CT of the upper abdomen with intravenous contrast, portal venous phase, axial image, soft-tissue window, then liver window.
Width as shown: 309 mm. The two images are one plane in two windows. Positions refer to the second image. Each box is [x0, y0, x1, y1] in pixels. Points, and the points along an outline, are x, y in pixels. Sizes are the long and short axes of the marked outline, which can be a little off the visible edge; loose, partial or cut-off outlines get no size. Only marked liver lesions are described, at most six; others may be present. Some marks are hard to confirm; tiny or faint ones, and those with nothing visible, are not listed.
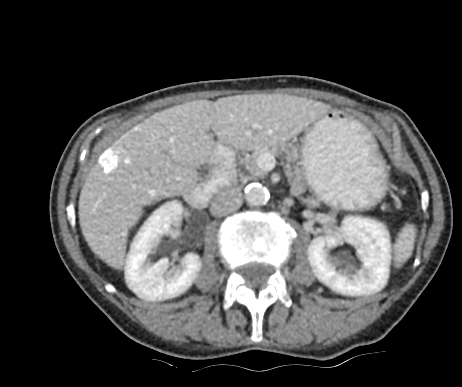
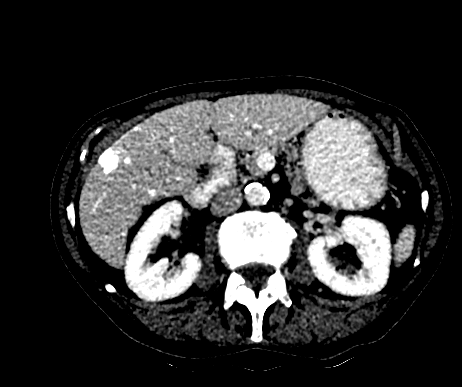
{"findings": "There is a rounded markedly hyperattenuating lesion in the right liver lobe, measuring about 1.4 x 1.3 cm.", "position": "[99, 150, 117, 170].", "impression": "Rounded markedly hyperattenuating lesion in the right liver lobe, 1.4 cm on this slice."}